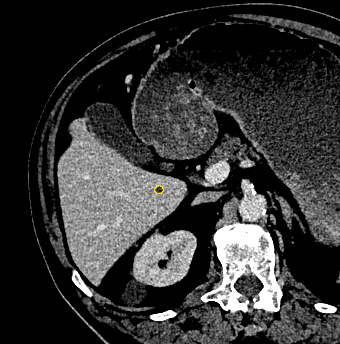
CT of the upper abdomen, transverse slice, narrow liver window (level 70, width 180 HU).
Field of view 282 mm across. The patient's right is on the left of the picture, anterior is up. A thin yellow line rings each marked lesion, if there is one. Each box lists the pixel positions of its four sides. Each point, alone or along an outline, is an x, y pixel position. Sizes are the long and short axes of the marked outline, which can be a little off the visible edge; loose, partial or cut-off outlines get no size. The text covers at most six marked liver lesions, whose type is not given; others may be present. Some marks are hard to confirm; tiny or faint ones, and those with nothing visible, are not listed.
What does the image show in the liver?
This slice shows a hypoattenuating focal lesion in the right hepatic lobe, about 6 mm. At this size it is too small to characterize.